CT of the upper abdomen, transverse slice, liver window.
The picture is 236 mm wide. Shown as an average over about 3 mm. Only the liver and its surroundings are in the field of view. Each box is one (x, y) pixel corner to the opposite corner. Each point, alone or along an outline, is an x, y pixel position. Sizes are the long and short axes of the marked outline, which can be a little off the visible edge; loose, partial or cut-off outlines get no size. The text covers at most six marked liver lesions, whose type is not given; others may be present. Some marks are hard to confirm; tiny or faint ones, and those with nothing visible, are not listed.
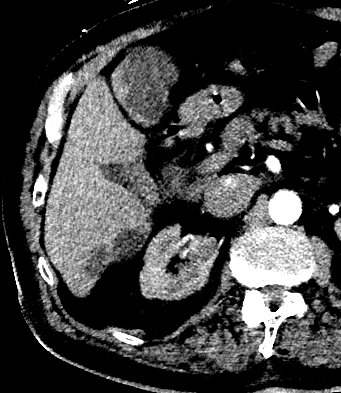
FINDINGS: This slice shows three marked areas, which belong to two liver lesions. (1) Hypoattenuating lesion, 51 by 38 mm, in the liver, outline 137,46 149,46 155,48 159,52 167,53 171,57 173,66 177,71 177,80 175,84 170,88 162,89 161,109 153,118 143,117 137,110 131,109 127,104 127,97 132,89 123,82 122,70 127,52. (2a) Ovoid hypoattenuating part, in the right lobe, at (128, 243). This slice passes near its upper end. (2b) Ovoid hypoattenuating part, in the right lobe, subcapsular, at (94, 267). This slice passes near its upper end. Lesion 1's attenuation is about 20 HU; the adjacent liver is about 60 HU.
Conclusion: Multiple liver lesions, up to 5.1 cm here. All are hypoattenuating to the liver.